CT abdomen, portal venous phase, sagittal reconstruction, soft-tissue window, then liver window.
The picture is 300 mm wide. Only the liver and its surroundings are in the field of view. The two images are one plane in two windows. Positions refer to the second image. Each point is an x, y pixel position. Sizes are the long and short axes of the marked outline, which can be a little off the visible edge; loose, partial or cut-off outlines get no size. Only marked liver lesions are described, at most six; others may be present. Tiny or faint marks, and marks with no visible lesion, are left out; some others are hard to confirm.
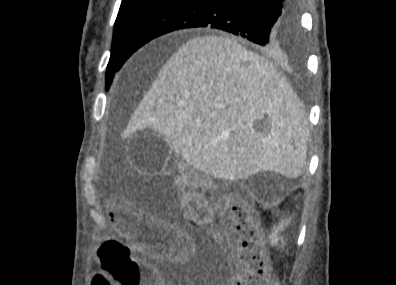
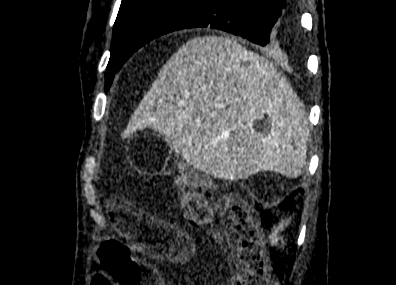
Findings: This plane shows two marked liver lesions. (1) Poorly enhancing, hypoattenuating focal lesion, 16 x 13 mm, in the right liver lobe, toward the back, at (262, 126). (2) Hypoattenuating lesion, 6 mm, in the right hepatic lobe, at (245, 63). At this size, lesion 2 is too small to characterize. Lesion 1's attenuation is about 55 HU; the adjacent liver is about 115 HU. Its margin is well defined.
Summary: Multiple liver lesions in the right lobe, up to 1.6 cm here.